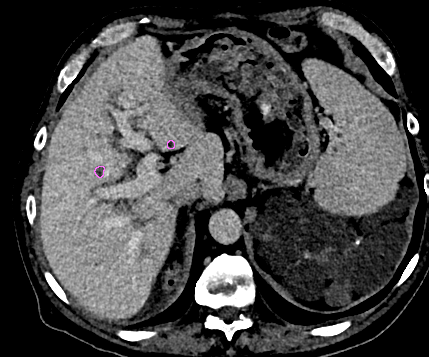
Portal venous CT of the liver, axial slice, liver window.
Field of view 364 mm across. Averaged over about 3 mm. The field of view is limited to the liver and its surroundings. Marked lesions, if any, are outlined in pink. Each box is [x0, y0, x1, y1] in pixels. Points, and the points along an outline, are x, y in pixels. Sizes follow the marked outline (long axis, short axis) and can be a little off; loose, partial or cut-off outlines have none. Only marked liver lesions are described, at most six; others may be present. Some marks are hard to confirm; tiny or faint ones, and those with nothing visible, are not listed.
Description: This slice shows two marked liver lesions. (1) 8 mm hypoattenuating lesion in the right hepatic lobe, at (99, 171). (2) Hypoattenuating focal lesion, 6 mm, in the liver, at (170, 144). At this size, lesion 2 is too small to characterize.
Conclusion: Two liver lesions, the largest 8 mm on this slice.